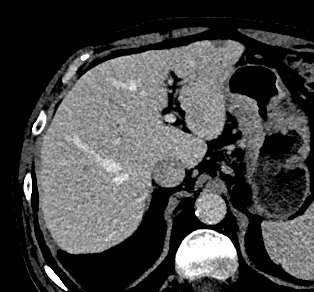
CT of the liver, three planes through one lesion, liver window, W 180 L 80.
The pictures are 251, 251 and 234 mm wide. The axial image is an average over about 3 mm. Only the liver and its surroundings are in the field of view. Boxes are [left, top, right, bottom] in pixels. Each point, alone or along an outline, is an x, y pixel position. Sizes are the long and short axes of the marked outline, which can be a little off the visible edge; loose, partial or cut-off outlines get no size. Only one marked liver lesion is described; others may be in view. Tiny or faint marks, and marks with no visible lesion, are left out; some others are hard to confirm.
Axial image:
There is a hypoattenuating lesion in the left hepatic lobe, measuring about 1.4 x 0.6 cm. Location on the image: [211, 40, 227, 46].
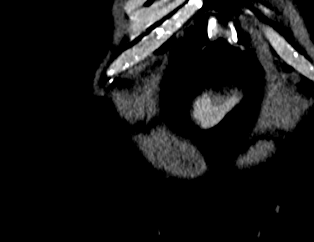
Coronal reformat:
1.3 x 1.1 cm. Its bounding box is [212, 92, 226, 105].
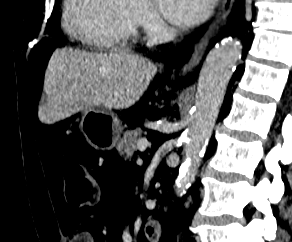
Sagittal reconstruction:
1.2 x 0.6 cm. Location on the image: [40, 92, 47, 105].
IMPRESSION: The lesion spans 14 mm transverse, 8 mm anteroposterior and 11 mm craniocaudal, volume about 0.53 mL.